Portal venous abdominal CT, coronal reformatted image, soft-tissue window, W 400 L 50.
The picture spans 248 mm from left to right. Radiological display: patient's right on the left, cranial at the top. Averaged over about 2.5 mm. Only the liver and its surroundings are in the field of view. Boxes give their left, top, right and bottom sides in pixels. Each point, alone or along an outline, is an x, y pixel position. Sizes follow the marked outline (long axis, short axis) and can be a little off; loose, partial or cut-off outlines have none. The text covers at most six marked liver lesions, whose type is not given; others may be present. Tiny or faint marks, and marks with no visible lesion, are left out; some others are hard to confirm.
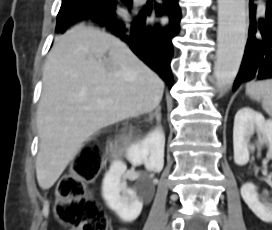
On this image: This plane shows a hypoattenuating focal lesion in the right lobe. It is hypoattenuating to the liver parenchyma by about 30 HU (85 versus 115 HU). Location on the image: (108, 62).
Impression: Hypoattenuating focal lesion in the right lobe.